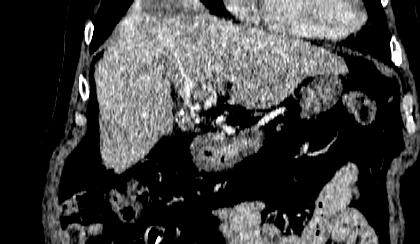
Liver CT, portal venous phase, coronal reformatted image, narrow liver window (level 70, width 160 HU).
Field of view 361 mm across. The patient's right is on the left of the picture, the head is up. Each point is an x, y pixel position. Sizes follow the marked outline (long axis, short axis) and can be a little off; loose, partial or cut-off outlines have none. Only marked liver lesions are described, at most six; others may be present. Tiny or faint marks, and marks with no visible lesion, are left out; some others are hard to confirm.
- Findings: At least two marked liver lesions are seen on this plane. (1) Lobulated hypoattenuating lesion in the liver, at (183, 15). (2) Hypoattenuating lesion in the liver, at (164, 60).
- Appearance: Lesion 1 measures about 65 HU against about 90 HU in the liver around it. It may consist of adjoining lesions.
- Impression: Multiple liver lesions.